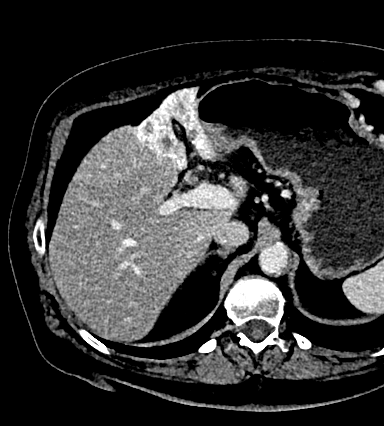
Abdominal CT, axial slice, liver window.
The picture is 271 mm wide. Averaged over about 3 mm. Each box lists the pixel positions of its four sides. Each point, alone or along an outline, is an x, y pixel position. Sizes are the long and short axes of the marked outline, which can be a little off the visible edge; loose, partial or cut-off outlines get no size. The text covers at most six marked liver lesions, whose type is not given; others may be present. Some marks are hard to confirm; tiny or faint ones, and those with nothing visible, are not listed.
A hypoattenuating lesion is seen in the liver. It is larger on the slices below. Location on the image: (166, 142).